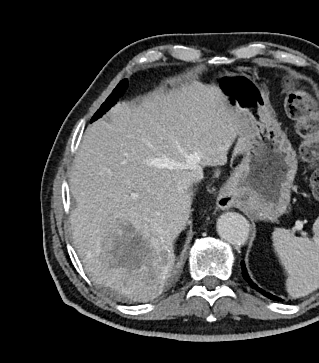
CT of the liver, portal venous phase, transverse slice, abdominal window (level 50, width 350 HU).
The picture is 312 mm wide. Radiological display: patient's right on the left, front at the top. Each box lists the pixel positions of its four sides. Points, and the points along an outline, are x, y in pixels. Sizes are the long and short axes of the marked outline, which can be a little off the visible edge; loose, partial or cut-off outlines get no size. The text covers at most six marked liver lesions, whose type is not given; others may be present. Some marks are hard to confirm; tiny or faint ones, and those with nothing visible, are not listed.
Two marked liver lesions are seen on this slice. (1) Ovoid hypoattenuating mass, 87 by 66 mm, in the right liver lobe, within left=100, top=215, right=168, bottom=300. (2) Hypoattenuating lesion, in the right liver lobe, at (73, 202). It is larger on the slices below. Lesion 1 measures about 75 HU against about 100 HU in the liver around it. It shows heterogeneous contrast enhancement, from about 40 to 110 HU.